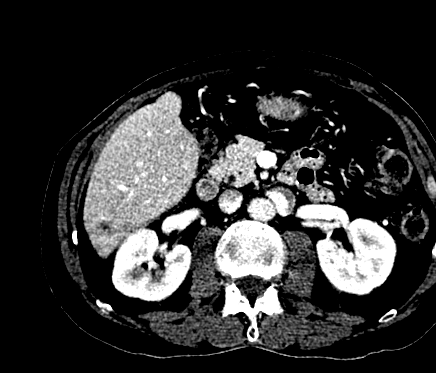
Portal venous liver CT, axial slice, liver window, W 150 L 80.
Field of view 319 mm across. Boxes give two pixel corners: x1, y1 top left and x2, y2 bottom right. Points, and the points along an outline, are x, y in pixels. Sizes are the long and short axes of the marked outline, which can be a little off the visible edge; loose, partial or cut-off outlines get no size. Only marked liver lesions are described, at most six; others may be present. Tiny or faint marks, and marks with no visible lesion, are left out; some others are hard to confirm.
A hypoattenuating, poorly enhancing lesion is seen in the right lobe; it measures about 13 by 10 mm on this slice. It measures about 60 HU against about 100 HU in the liver around it. Position: x1=97 y1=222 x2=114 y2=235.